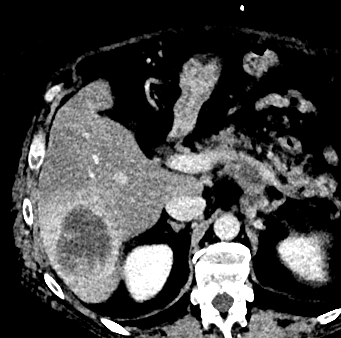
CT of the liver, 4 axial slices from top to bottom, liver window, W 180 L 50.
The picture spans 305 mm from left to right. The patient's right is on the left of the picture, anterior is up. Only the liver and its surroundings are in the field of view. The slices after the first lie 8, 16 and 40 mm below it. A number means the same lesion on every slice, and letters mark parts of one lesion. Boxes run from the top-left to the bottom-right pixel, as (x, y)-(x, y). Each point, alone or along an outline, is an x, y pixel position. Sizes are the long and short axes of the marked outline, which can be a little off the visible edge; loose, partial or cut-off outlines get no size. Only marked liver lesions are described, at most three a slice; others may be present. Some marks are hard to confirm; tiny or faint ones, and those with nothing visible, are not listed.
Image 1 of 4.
(1) There is a hypoattenuating lesion in the right hepatic lobe, posteriorly. It is hypoattenuating to the liver parenchyma by about 50 HU (30 versus 80 HU). Location on the image: (85, 237).
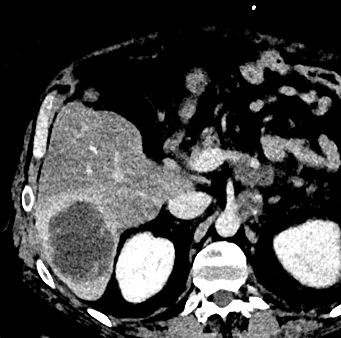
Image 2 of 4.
(1) There is a hypoattenuating mass lesion in the right lobe, measuring about 72 x 57 mm. Its attenuation is about 25 HU; the adjacent liver is about 80 HU. Position: (49, 202)-(113, 281).
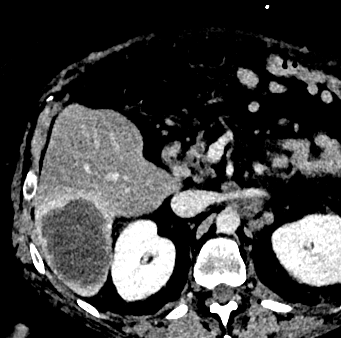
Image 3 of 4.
(1) An ovoid hypoattenuating lesion is seen in the right hepatic lobe; it measures about 77 x 58 mm on this slice. It is hypoattenuating to the liver parenchyma by about 55 HU (20 versus 75 HU). Location on the image: (42, 200)-(111, 285).
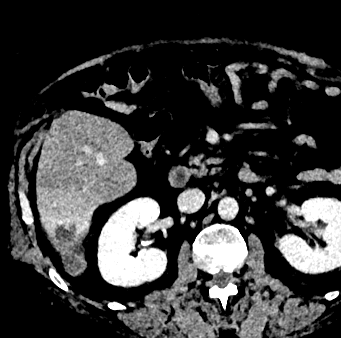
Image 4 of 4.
(1) A lobulated hypoattenuating lesion is seen in the right hepatic lobe, posteriorly, subcapsular. This slice passes near its lower end. It is hypoattenuating to the liver parenchyma by about 25 HU (40 versus 65 HU). It may consist of adjoining lesions. Position: (66, 237).
IMPRESSION: The scan holds one marked liver lesion in the right lobe.